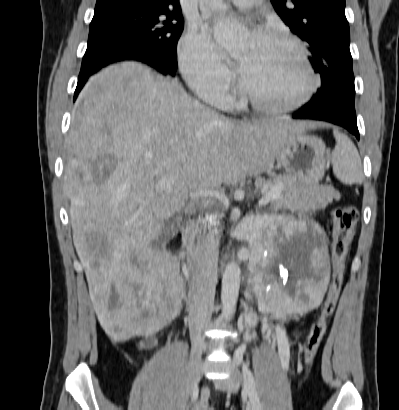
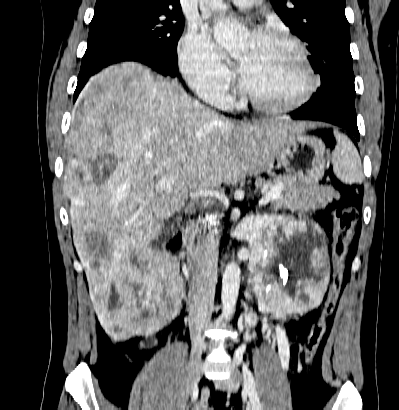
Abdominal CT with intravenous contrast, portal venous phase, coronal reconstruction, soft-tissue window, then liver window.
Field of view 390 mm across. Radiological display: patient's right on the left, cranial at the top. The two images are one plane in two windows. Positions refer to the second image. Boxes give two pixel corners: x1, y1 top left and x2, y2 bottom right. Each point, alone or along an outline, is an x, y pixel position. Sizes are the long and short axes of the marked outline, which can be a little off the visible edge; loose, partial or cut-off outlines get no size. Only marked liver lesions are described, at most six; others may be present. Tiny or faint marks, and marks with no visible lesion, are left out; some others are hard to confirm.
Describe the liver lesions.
This plane shows at least four marked areas, which belong to at least three liver lesions. (1) Large lobulated heterogeneously enhancing lesion in the right hepatic lobe, at (113, 118). (2a) Large lobulated part with heterogeneous contrast enhancement in the right liver lobe, at (129, 303). (3) 40 by 28 mm hypoattenuating lesion in the right liver lobe, outline 91,229 104,233 111,248 110,259 104,261 97,269 91,267 80,241 81,233 83,231 90,231. (2b) Hypoattenuating part in the right lobe, at (135, 258).
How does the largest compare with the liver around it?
Lesion 1 may consist of adjoining lesions.